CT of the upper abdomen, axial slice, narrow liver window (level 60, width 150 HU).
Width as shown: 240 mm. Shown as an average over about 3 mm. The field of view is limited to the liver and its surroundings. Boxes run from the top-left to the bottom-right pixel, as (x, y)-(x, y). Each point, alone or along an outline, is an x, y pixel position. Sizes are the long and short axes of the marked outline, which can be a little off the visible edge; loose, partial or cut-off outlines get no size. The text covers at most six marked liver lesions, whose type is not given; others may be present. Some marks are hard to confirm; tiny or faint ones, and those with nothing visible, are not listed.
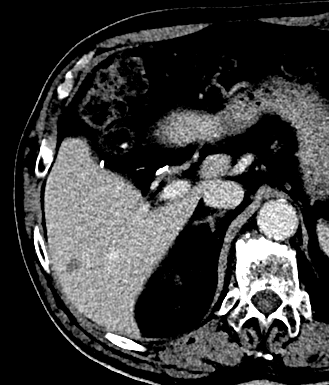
Findings: An ovoid hypoattenuating focal lesion is seen in the right lobe, toward the back; it measures about 1.2 x 0.9 cm on this slice. It is hypoattenuating to the liver parenchyma by about 30 HU (55 versus 85 HU). Outline: (71, 259) (78, 260) (80, 262) (80, 266) (72, 272) (67, 272) (66, 264).
IMPRESSION: Ovoid hypoattenuating focal lesion, 1.2 cm, in the right lobe.